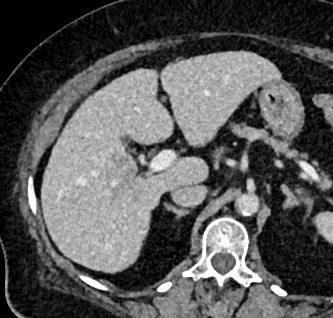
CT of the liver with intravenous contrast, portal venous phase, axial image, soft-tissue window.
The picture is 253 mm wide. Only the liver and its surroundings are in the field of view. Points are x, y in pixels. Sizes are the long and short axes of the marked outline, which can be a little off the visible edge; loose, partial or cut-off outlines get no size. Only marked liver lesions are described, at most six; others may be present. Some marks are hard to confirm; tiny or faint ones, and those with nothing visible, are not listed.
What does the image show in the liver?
A hypoattenuating mass lesion is seen in the right hepatic lobe.
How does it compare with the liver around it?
Its attenuation is about 90 HU; the adjacent liver is about 110 HU.
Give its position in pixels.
Location on the image: (121, 168).